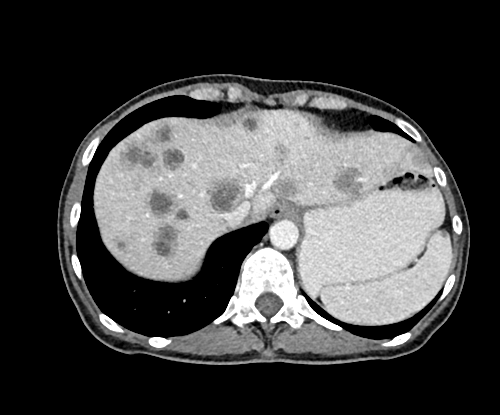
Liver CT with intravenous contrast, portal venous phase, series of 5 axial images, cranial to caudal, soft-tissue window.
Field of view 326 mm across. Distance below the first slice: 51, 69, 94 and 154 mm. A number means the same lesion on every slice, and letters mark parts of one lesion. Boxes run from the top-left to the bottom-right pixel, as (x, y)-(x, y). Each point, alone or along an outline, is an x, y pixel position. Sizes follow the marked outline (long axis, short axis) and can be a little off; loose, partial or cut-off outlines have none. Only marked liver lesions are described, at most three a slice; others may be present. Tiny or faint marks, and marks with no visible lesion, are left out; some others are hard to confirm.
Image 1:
This slice shows 11 marked liver lesions. (1) Hypoattenuating lesion mainly in the right lobe, at (155, 150). (2) Round hypoattenuating lesion, 2.5 x 2.2 cm, in the liver, within (208, 178)-(243, 211). (3) 2.9 x 1.7 cm hypoattenuating, poorly enhancing focal lesion in the right lobe, within (149, 190)-(188, 220). Lesion 1's attenuation is about 75 HU; the adjacent liver is about 135 HU. It is partially enhancing, ranging from about 30 to 120 HU.
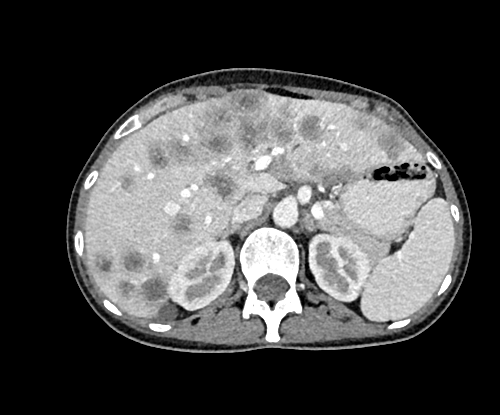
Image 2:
This slice shows seven marked areas, which belong to six liver lesions. (4a) Large hypoattenuating part in the liver, at (249, 119). (5) Hypoattenuating lesion, 3.9 x 2.5 cm overall, in the right liver lobe, posteriorly, within (118, 250)-(167, 301). (6) Lobulated hypoattenuating lesion in the left liver lobe, 4.0 x 1.5 cm overall, outline (357, 112) (364, 112) (369, 115) (373, 119) (373, 122) (380, 126) (388, 135) (390, 133) (395, 133) (399, 136) (400, 145) (398, 149) (401, 154) (397, 158) (389, 158) (377, 146) (368, 131) (359, 129) (353, 124) (352, 118). Part 4a's attenuation is about 95 HU; the adjacent liver is about 145 HU. It enhances unevenly, from about 50 to 140 HU.
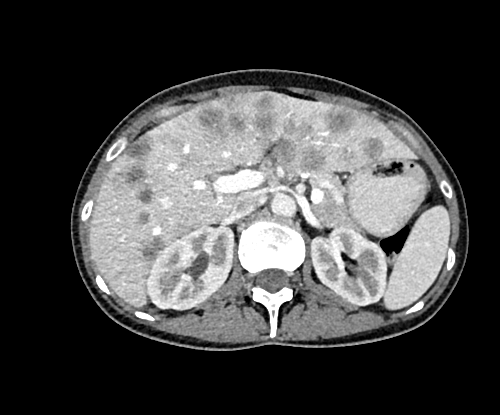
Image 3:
This slice shows at least seven marked areas, which belong to at least five liver lesions. (4) Large hypoattenuating mass lesion, in the liver, at (273, 123). (7) Hypoattenuating lesion in the right hepatic lobe, at (137, 150). This slice passes near its upper end. (6a) Hypoattenuating part, in the left lobe, at (336, 122). Lesion 4 is hypoattenuating to the liver parenchyma by about 40 HU (105 versus 145 HU). It shows heterogeneous contrast enhancement, from about 60 to 145 HU.
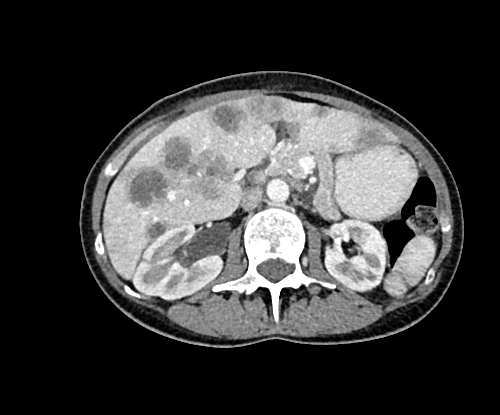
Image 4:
This slice shows six marked areas, which belong to five liver lesions. (7) Lobulated hypoattenuating mass lesion mainly in the right lobe, 6.9 x 3.9 cm overall, within (128, 137)-(230, 207). (4a) Hypoattenuating part, in the liver, at (229, 118). This slice passes near its lower end. (6) Oval hypoattenuating lesion, in the left lobe, at (365, 138). It is larger on the slices above. Lesion 7 measures about 80 HU against about 150 HU in the liver around it. It enhances only in part, measuring from about 35 to 125 HU.
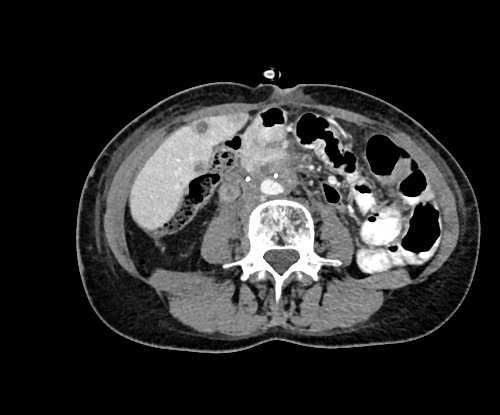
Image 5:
This slice shows two marked liver lesions. (8) 0.9 cm hypoattenuating lesion in the liver, within (196, 122)-(207, 133). (9) 0.7 cm hypoattenuating focal lesion in the right lobe, subcapsular, within (194, 163)-(204, 172). At this size, lesion 9 is too small to characterize.
Summary: The scan holds more than 15 marked liver lesions in both lobes.